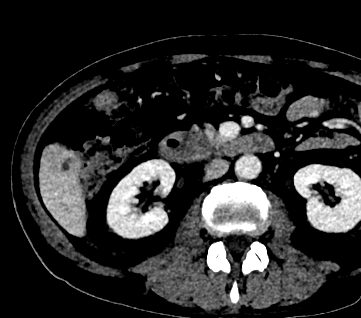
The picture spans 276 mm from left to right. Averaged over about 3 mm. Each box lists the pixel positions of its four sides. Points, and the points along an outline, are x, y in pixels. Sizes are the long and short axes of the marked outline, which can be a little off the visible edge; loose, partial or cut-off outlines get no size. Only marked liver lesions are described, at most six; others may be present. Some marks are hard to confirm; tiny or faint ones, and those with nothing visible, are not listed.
Liver CT with intravenous contrast, portal venous phase, axial slice, narrow liver window (level 80, width 150 HU).
Findings: A poorly enhancing, hypoattenuating lesion is seen in the right hepatic lobe; it measures about 11 by 8 mm on this slice. Its attenuation is about 50 HU; the adjacent liver is about 90 HU. Position: left=61, top=158, right=72, bottom=170.
Summary: Poorly enhancing, hypoattenuating lesion, 1.1 cm, in the right hepatic lobe.